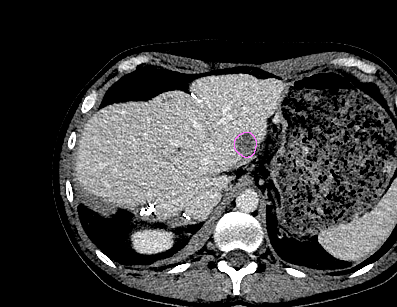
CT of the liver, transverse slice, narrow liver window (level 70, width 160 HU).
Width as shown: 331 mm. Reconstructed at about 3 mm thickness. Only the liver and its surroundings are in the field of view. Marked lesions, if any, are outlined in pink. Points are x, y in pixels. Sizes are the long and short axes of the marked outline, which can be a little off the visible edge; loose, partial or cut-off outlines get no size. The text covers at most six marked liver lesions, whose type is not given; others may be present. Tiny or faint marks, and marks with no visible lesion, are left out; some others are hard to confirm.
- Findings: A rounded hypoattenuating focal lesion is seen in the liver; it measures about 20 by 18 mm on this slice.
- Appearance: It is hypoattenuating to the liver parenchyma by about 45 HU (55 versus 100 HU).
- Impression: Rounded hypoattenuating focal lesion in the liver, up to 2.0 cm here.